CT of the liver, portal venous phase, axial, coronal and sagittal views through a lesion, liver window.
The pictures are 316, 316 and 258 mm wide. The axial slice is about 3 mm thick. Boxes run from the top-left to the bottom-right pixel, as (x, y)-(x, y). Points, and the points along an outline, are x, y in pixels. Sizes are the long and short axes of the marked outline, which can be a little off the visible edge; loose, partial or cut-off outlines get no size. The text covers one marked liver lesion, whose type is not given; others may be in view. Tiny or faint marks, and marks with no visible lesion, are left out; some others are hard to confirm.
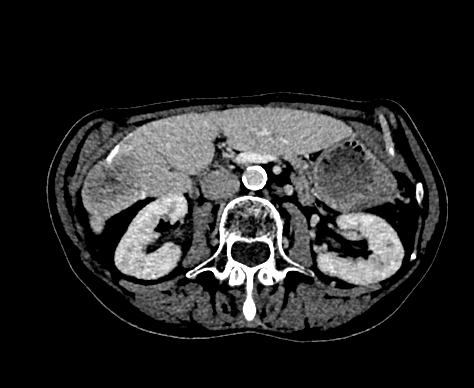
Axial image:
There is an ovoid hypoattenuating lesion in the right lobe, measuring about 4.2 x 3.0 cm. It is hypoattenuating to the liver parenchyma by about 20 HU (70 versus 90 HU). Its bounding box is (85, 154)-(139, 206).
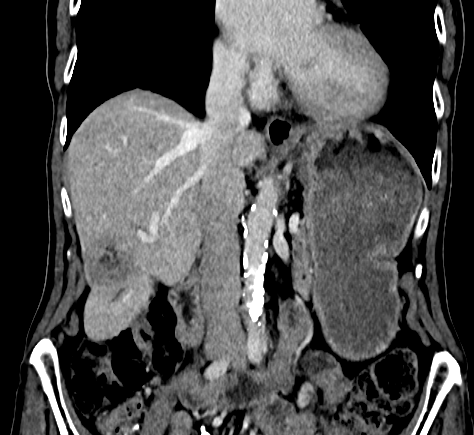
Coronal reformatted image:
3.8 x 3.4 cm. Its bounding box is (87, 237)-(139, 287).
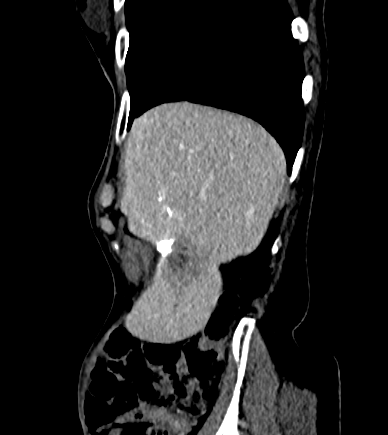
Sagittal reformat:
Location on the image: (183, 264).
Summary: Ovoid hypoattenuating lesion in the right lobe.